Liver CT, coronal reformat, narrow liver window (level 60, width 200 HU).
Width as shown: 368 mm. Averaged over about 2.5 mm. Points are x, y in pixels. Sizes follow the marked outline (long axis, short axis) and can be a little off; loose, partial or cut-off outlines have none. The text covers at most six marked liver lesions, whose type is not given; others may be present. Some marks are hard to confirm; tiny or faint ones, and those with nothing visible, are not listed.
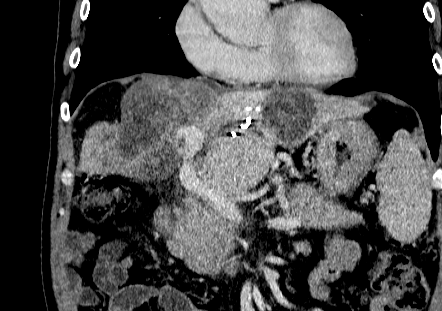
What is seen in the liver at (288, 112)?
Hypoattenuating lesion in the left liver lobe, about 4.9 x 4.5 cm. It measures about 30 HU against about 75 HU in the liver around it.
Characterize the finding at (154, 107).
Large hypoattenuating lesion mostly in the right hepatic lobe, subcapsular. Its attenuation is about 40 HU; the adjacent liver is about 75 HU. Its outline is notched, as when neighboring lesions touch.